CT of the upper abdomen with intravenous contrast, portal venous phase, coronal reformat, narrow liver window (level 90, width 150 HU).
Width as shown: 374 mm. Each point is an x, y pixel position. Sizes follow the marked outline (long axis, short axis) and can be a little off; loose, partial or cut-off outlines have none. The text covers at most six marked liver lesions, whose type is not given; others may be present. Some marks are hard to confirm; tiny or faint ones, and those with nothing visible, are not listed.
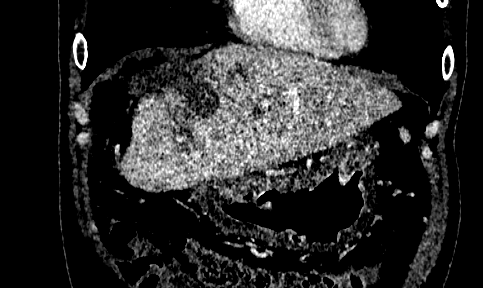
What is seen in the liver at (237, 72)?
Hypoattenuating, poorly enhancing focal lesion in the left lobe. It measures about 55 HU against about 95 HU in the liver around it.
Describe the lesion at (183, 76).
Poorly enhancing, hypoattenuating lesion in the liver, about 67 x 32 mm overall. It is hypoattenuating to the liver parenchyma by about 55 HU (35 versus 90 HU). Its outline is notched, as when neighboring lesions touch.